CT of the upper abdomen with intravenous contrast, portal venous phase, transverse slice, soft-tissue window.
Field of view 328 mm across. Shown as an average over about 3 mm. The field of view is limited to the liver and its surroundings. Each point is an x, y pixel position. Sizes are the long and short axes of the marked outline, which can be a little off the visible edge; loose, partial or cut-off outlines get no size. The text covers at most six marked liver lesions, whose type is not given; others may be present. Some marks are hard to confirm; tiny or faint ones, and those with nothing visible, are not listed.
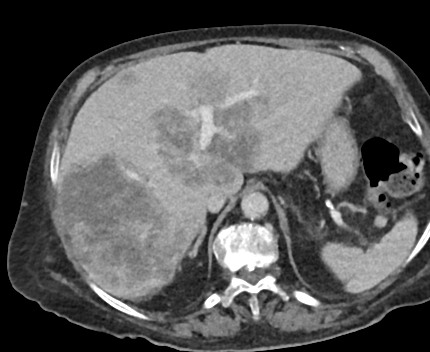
FINDINGS: This slice shows four marked areas, which belong to two liver lesions. (1a) 11.4 x 7.7 cm hypoattenuating part in the right hepatic lobe, at (118, 226). (1b) Hypoattenuating part in the liver, 8.7 x 7.2 cm overall, at (237, 147). (1c) Oval hypoattenuating part, 2.7 x 2.0 cm, mainly in the left lobe, at (212, 85). (2) 1.3 x 1.1 cm hypoattenuating lesion in the right hepatic lobe, anteriorly, at (128, 77). Part 1a measures about 60 HU against about 110 HU in the liver around it. It is partially enhancing, ranging from about 30 to 95 HU.
IMPRESSION: Multiple liver lesions in both lobes, up to 11.4 cm here. All are hypoattenuating to the liver.